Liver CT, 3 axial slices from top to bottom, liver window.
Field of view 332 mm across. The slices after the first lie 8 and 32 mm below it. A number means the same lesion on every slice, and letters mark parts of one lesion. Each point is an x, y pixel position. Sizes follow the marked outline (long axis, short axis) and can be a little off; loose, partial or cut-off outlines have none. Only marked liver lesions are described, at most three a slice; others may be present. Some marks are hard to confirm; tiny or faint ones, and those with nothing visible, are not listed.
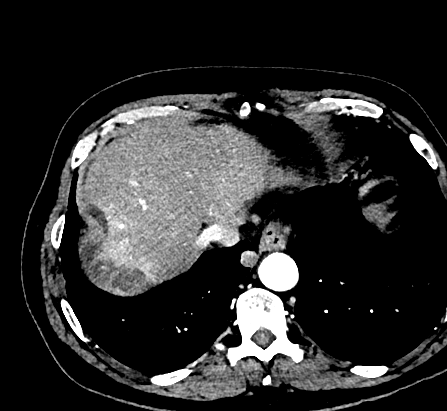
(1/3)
(1) A hypoattenuating lesion is seen in the right liver lobe, subcapsular; it measures about 44 x 20 mm on this slice. It measures about 40 HU against about 85 HU in the liver around it.
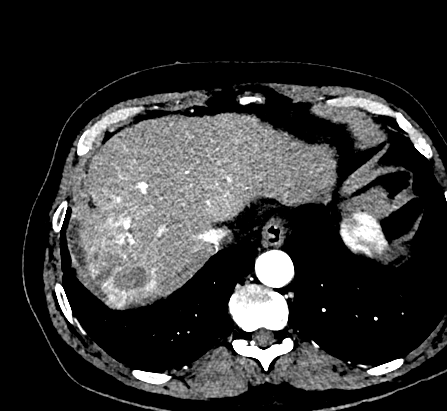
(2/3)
(1) Lobulated hypoattenuating mass lesion in the right liver lobe. Its attenuation is about 50 HU; the adjacent liver is about 75 HU. Its outline is notched, as when neighboring lesions touch. Position: (110, 267).
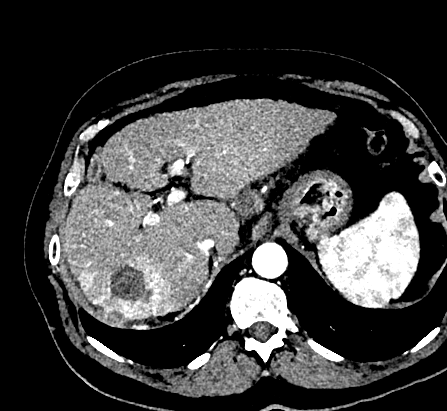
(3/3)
(1) Hypoattenuating mass lesion in the right lobe, about 30 x 25 mm. Its attenuation is about 30 HU; the adjacent liver is about 80 HU.
IMPRESSION: These slices show one marked liver lesion in the right lobe.